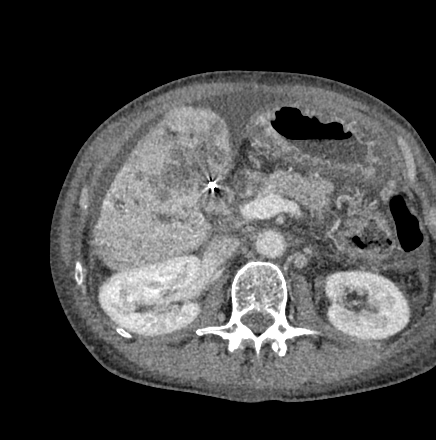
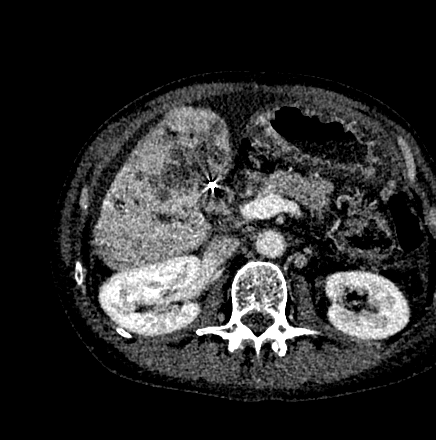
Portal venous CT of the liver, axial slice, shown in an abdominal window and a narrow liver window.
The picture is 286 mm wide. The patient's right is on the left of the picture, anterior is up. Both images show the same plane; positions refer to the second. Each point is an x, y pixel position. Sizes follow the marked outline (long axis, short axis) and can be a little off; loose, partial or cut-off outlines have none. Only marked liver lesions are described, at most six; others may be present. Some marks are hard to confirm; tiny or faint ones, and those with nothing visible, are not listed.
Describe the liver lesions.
There is a large hypoattenuating lesion in the liver. This slice passes near its lower end.
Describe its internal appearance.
Its attenuation is about 75 HU; the adjacent liver is about 115 HU. It enhances only in part, measuring from about 35 to 120 HU. It may consist of adjoining lesions.
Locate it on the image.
Position: (189, 141).